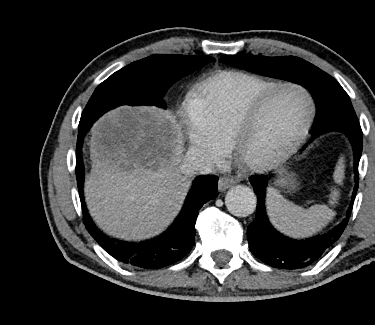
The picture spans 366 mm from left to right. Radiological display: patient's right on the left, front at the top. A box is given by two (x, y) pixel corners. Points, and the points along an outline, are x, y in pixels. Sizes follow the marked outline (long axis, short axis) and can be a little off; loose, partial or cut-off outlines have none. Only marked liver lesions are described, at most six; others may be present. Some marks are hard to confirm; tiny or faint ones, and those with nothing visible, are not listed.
CT of the upper abdomen, portal venous phase, axial image, soft-tissue window.
FINDINGS: This slice shows an oval poorly enhancing, hypoattenuating lesion mainly in the right lobe, subcapsular, about 88 by 64 mm. Its attenuation is about 40 HU; the adjacent liver is about 80 HU. Outline: (118, 108) (148, 109) (161, 113) (171, 119) (177, 129) (179, 137) (179, 153) (176, 158) (169, 164) (155, 171) (143, 167) (136, 167) (132, 170) (125, 171) (109, 165) (98, 158) (91, 146) (92, 130) (98, 121).
Conclusion: Oval poorly enhancing, hypoattenuating lesion mainly in the right lobe, 8.8 cm on this slice.